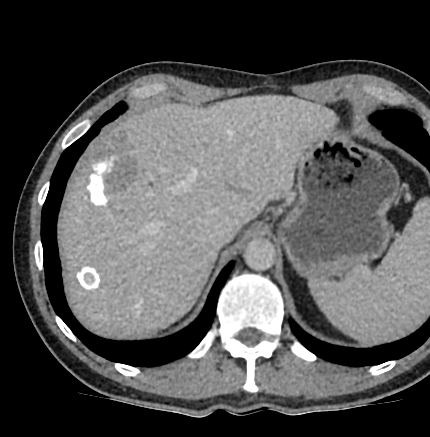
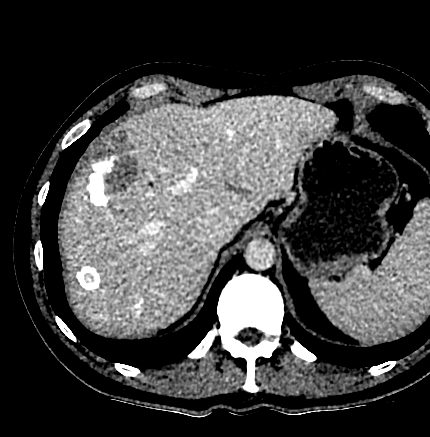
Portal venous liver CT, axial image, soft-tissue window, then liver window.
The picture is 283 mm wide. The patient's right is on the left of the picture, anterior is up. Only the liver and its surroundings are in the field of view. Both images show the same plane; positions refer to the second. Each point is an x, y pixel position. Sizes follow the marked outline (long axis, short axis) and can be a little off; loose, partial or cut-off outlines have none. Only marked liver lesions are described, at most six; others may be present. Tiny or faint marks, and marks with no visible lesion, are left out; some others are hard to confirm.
FINDINGS: This slice shows two marked liver lesions. (1) 5.1 x 3.4 cm heterogeneous lesion mostly in the right hepatic lobe, at (115, 166). (2) Rounded hyperattenuating lesion, 1.4 x 1.2 cm, in the right liver lobe, at (88, 279). A markedly hyperattenuating focus of over 500 HU lies within lesion 1.
Summary: Multiple liver lesions in the right lobe, up to 5.1 cm here.